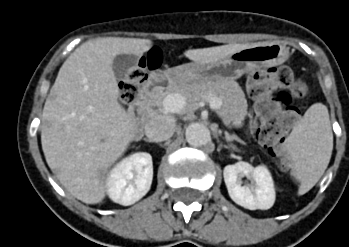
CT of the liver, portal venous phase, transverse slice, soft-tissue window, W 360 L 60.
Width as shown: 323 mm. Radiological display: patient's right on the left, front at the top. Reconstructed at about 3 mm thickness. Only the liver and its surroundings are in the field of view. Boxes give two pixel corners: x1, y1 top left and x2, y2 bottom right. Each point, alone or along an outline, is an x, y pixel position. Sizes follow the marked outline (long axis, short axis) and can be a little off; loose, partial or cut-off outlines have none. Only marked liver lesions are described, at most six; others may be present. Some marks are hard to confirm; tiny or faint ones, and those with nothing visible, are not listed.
This slice shows three marked liver lesions. (1) 8 mm hypoattenuating lesion in the right liver lobe, within x1=43 y1=120 x2=51 y2=127. (2) Hypoattenuating focal lesion, 6 mm, in the right lobe, within x1=100 y1=138 x2=105 y2=142. (3) Hypoattenuating lesion in the right liver lobe, toward the back, at (101, 172). Lesions 1 and 2 are too small to characterize.